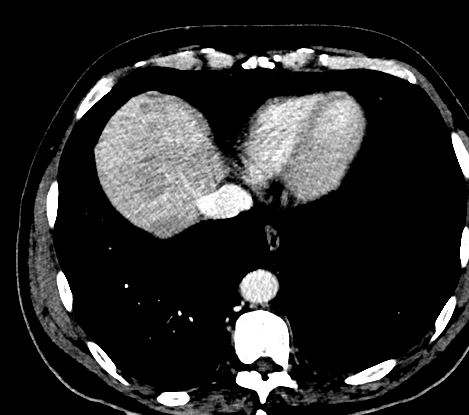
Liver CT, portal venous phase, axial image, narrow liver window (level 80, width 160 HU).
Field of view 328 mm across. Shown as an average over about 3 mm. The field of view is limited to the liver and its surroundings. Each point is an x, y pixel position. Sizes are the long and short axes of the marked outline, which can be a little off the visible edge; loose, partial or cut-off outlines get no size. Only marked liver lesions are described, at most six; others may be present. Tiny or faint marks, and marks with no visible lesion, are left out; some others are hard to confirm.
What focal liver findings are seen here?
This slice shows at least two marked liver lesions. (1) Slightly hypoattenuating mass in the liver, at (153, 182). (2) 6 mm hypoattenuating lesion in the liver, at (145, 106). At this size, lesion 2 is too small to characterize.
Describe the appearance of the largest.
Lesion 1 is hypoattenuating to the liver parenchyma by about 15 HU (95 versus 110 HU).